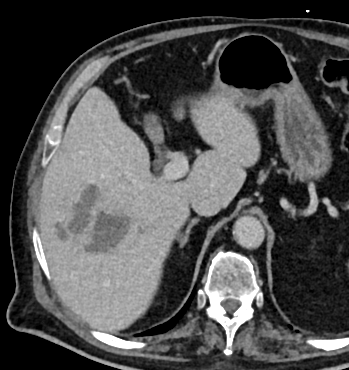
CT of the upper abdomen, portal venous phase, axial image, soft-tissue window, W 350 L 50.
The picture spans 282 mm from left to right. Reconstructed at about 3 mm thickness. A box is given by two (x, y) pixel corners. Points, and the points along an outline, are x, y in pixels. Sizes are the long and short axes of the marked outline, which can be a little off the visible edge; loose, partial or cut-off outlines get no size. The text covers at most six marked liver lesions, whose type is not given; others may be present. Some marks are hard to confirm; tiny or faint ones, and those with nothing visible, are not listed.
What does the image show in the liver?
This slice shows a lobulated hypoattenuating lesion in the right hepatic lobe, about 6.3 x 5.6 cm overall.
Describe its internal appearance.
Its attenuation is about 40 HU; the adjacent liver is about 95 HU. It enhances only in part, measuring from about 20 to 85 HU. Its outline is notched, as when neighboring lesions touch. Its margin is well defined.
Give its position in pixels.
It lies within (55, 185)-(132, 253).